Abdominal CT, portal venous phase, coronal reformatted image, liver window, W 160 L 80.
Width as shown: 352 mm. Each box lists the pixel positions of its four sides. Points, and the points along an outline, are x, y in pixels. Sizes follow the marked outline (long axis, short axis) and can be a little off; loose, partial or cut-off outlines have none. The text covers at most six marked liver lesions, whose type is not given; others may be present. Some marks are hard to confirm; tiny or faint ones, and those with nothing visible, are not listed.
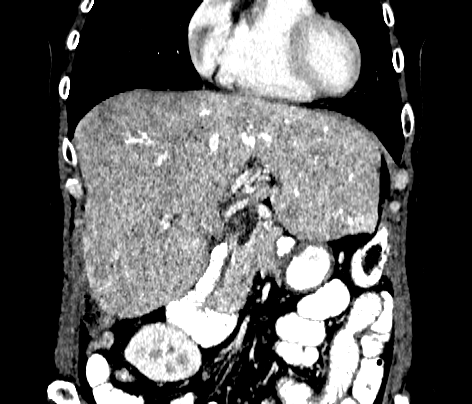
FINDINGS: Faintly hypoattenuating lesion in the right hepatic lobe. Its attenuation is about 90 HU; the adjacent liver is about 100 HU. It lies at (100, 260).
Conclusion: Faintly hypoattenuating lesion in the right hepatic lobe.